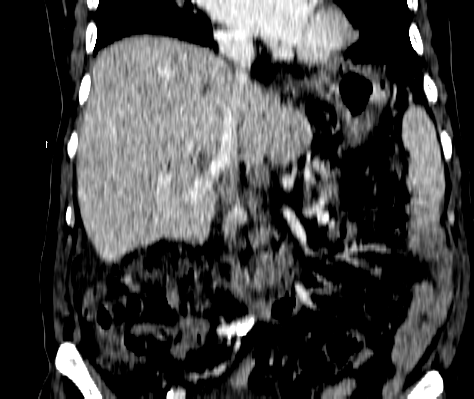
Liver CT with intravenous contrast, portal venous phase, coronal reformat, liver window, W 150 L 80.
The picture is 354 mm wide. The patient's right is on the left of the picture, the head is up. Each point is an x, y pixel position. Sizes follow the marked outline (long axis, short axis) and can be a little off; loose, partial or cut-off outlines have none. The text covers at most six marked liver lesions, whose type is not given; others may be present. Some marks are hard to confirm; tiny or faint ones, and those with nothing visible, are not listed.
This plane shows at least two marked liver lesions. (1) 1.7 x 1.0 cm hypoattenuating lesion in the liver, at (204, 160). (2) 0.9 cm hypoattenuating focal lesion in the liver, at (205, 88). At this size, lesion 2 is too small to characterize. Lesion 1's attenuation is about 65 HU; the adjacent liver is about 105 HU.